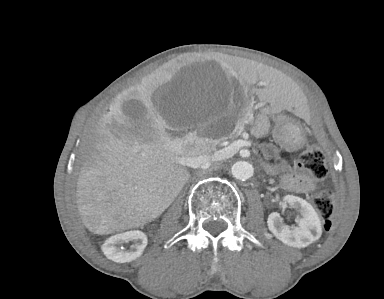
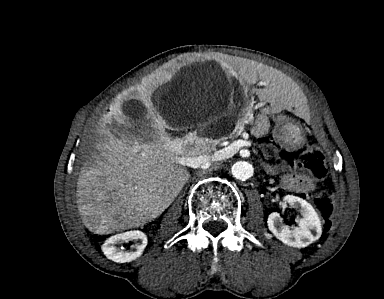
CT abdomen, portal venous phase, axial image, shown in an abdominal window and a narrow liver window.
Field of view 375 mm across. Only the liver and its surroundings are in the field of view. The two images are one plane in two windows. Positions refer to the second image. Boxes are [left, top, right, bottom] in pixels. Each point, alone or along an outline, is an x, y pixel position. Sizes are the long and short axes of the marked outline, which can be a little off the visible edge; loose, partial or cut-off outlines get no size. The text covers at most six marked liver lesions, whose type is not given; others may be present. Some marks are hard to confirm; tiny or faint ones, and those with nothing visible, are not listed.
{"findings": "At least two marked liver lesions are seen on this slice. (1) Large hypoattenuating lesion mostly in the left hepatic lobe, at (193, 94). (2) Hypoattenuating mass, 5.4 x 4.3 cm, mostly in the right hepatic lobe, outline 131,92 133,92 135,97 145,106 149,115 154,120 155,125 158,130 158,138 153,142 149,143 128,142 123,139 120,139 113,136 109,132 106,126 106,124 110,118 112,117 116,118 121,115 121,103.", "appearance": "Lesion 1 is hypoattenuating to the liver parenchyma by about 60 HU (40 versus 100 HU). It is well defined.", "impression": "Multiple liver lesions in both lobes."}